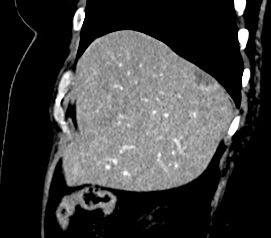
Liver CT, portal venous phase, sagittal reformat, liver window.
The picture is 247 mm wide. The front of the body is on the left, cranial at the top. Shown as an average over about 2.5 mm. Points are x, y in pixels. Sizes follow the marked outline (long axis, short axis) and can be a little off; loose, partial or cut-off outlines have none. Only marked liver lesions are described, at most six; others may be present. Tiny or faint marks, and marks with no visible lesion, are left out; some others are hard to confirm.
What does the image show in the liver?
This plane shows a hypoattenuating lesion in the right hepatic lobe, posteriorly.
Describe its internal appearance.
Its attenuation is about 50 HU; the adjacent liver is about 80 HU.
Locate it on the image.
Location on the image: (202, 80).